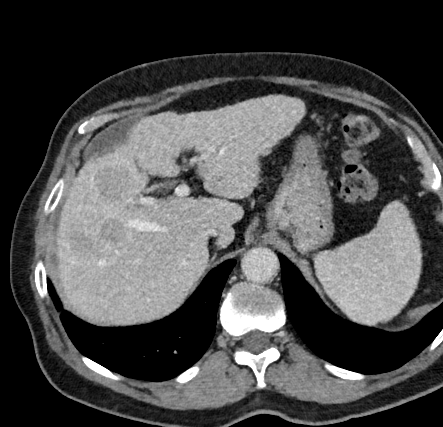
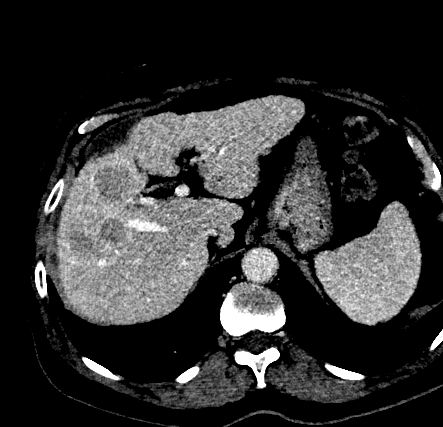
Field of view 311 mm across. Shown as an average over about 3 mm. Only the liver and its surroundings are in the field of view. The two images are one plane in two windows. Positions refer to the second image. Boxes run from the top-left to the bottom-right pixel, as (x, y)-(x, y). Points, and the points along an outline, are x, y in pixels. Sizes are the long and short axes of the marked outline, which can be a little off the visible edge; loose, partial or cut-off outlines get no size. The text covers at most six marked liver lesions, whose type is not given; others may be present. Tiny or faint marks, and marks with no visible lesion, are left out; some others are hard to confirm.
Liver CT, portal venous phase, axial slice, soft-tissue window, then liver window.
At least two marked liver lesions are seen on this slice. (1) 2.6 x 2.5 cm round hypoattenuating lesion in the right lobe, within (95, 167)-(129, 200). (2) Hypoattenuating lesion, 1.7 x 1.6 cm, in the right lobe, within (100, 219)-(123, 241). Lesion 1 is hypoattenuating to the liver parenchyma by about 25 HU (100 versus 125 HU).